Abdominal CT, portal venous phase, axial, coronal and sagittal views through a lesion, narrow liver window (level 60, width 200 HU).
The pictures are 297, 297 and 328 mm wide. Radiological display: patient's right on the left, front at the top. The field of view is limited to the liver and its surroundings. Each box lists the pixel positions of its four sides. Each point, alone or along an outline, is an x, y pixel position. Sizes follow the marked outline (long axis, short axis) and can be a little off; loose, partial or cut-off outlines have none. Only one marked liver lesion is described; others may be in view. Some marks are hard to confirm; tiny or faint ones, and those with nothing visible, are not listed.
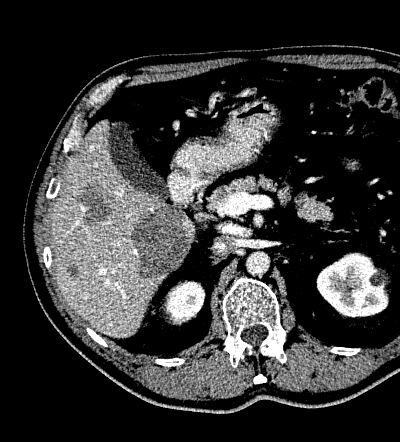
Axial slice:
This slice shows a hypoattenuating, poorly enhancing mass lesion mostly in the right hepatic lobe, subcapsular, about 55 x 43 mm. Its attenuation is about 50 HU; the adjacent liver is about 85 HU. Location on the image: left=131, top=207, right=190, bottom=277.
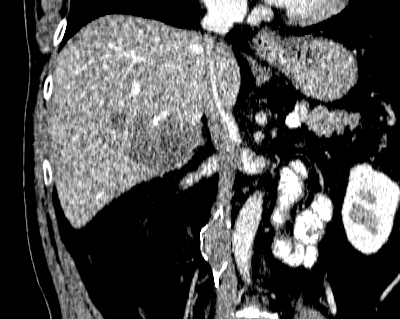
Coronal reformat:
64 x 45 mm overall. It lies within left=111, top=111, right=195, bottom=173.
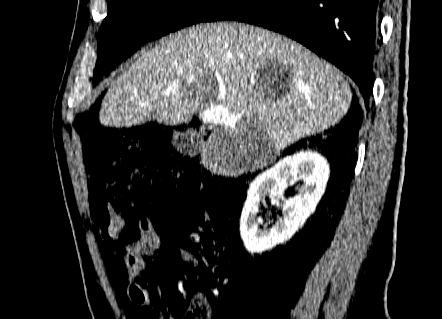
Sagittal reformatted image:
51 x 42 mm. Its bounding box is left=208, top=115, right=276, bottom=173.
IMPRESSION: The lesion has a longest axial diameter of 57 mm over all slices, spans 48 mm from top to bottom and holds about 54 mL.